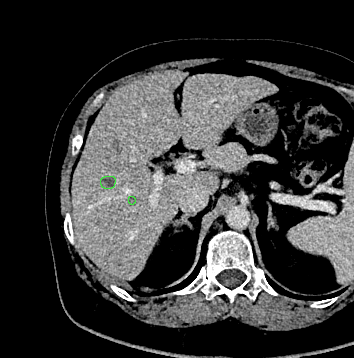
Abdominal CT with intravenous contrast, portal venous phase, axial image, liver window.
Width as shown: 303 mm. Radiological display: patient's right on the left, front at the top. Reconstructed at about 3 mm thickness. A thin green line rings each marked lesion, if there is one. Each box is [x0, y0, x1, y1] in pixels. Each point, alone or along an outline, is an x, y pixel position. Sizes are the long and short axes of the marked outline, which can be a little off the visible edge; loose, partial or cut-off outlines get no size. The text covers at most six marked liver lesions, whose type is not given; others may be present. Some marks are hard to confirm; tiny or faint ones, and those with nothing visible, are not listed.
FINDINGS: This slice shows two marked liver lesions. (1) 12 x 10 mm hypoattenuating lesion in the right hepatic lobe, at (107, 182). (2) 6 mm hypoattenuating lesion in the right lobe, at (131, 199). Lesion 2 is too small to characterize. Lesion 1 measures about 35 HU against about 80 HU in the liver around it.
Conclusion: Two liver lesions in the right lobe, the largest 1.2 cm on this slice.